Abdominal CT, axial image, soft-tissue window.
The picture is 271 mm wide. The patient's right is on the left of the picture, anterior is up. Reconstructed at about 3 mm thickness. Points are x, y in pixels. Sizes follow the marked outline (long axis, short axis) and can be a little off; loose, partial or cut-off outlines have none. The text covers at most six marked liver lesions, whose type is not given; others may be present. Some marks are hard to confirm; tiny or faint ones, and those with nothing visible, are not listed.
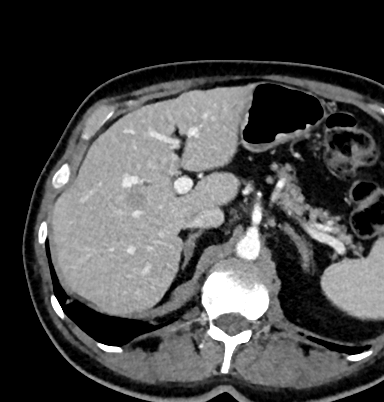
FINDINGS: Hypoattenuating focal lesion in the right hepatic lobe, about 16 x 14 mm. It is hypoattenuating to the liver parenchyma by about 30 HU (90 versus 120 HU).
Summary: Hypoattenuating focal lesion, 1.6 cm, in the right hepatic lobe.